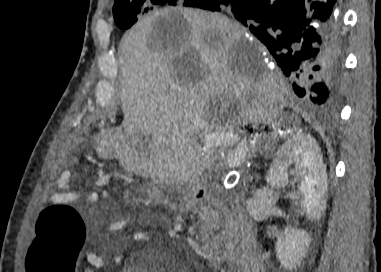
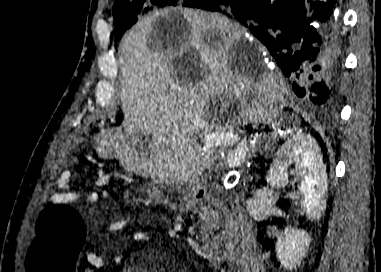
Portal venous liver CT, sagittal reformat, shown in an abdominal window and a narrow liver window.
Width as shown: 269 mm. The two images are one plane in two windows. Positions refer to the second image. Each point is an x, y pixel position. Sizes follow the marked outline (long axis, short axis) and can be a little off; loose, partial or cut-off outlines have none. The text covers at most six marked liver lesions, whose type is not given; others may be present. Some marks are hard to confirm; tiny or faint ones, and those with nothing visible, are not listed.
On this image: There are four marked areas on this plane; they are parts of two liver lesions. (1a) Large hypoattenuating, poorly enhancing part mainly in the right lobe, at (245, 58). (1b) Lobulated hypoattenuating, poorly enhancing part in the liver, 56 x 34 mm overall, at (170, 33). (2) Hypoattenuating lesion, 21 x 18 mm, in the liver, at (140, 144). (1c) Rounded hypoattenuating part, 18 x 16 mm, in the liver, at (212, 39). Part 1a measures about 35 HU against about 80 HU in the liver around it. It could be a cluster of lesions or two adjacent lesions that have merged.
Summary: Multiple liver lesions. All are hypoattenuating to the liver.